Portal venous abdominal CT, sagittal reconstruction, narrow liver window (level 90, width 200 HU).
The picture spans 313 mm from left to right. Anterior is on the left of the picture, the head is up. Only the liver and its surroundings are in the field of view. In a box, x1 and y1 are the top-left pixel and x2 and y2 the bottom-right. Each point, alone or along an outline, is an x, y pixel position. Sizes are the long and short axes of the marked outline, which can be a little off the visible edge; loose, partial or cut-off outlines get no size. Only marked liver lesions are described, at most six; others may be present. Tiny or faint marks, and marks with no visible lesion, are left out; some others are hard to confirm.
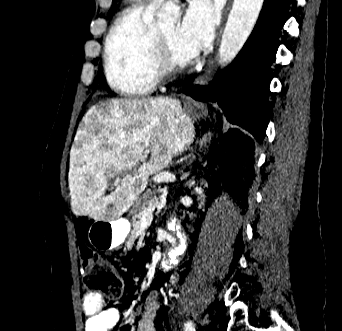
Description: This plane shows at least two marked liver lesions. (1) Large nearly isoattenuating lesion in the left liver lobe, at (97, 135). (2) Hypoattenuating lesion, 1.4 x 1.1 cm, in the left hepatic lobe, within x1=106 y1=203 x2=117 y2=218. Lesion 1 may consist of adjoining lesions.
Conclusion: Multiple liver lesions in the left lobe.